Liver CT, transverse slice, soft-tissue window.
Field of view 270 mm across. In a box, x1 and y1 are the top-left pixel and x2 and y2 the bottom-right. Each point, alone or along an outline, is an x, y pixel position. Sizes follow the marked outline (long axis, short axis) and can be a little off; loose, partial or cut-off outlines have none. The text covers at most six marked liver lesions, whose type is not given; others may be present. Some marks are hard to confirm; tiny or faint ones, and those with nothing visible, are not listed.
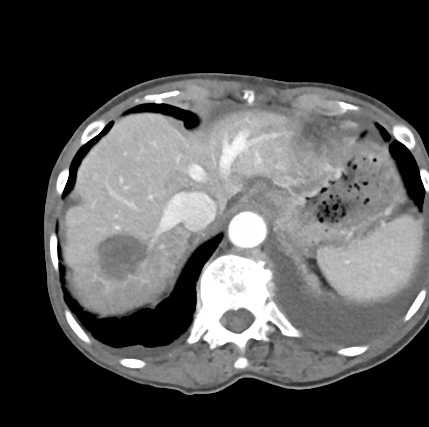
This slice shows a hypoattenuating mass lesion in the right hepatic lobe, about 34 x 28 mm. It measures about 45 HU against about 120 HU in the liver around it. It is well defined. Its edge follows 119,233 128,234 140,239 149,249 148,257 137,271 122,280 108,278 102,273 97,253 97,246 101,241.